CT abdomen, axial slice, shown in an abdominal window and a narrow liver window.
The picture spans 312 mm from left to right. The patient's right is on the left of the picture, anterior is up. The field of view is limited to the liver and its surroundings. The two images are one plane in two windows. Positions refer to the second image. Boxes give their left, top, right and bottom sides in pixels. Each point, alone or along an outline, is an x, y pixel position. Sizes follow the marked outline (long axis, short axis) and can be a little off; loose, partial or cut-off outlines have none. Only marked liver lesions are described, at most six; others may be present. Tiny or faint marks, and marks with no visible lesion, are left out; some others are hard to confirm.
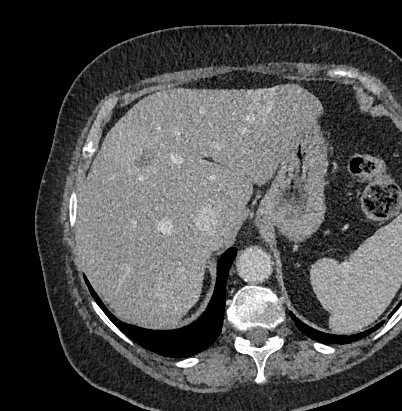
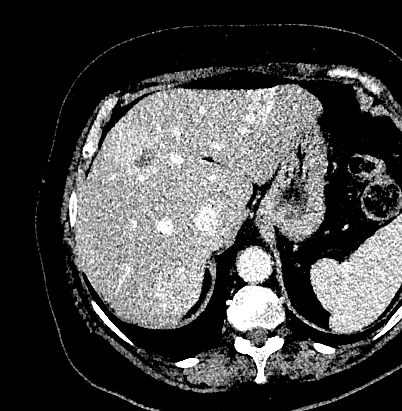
- Findings: This slice shows an ovoid hypoattenuating focal lesion in the liver, about 17 x 11 mm.
- Appearance: It measures about 40 HU against about 85 HU in the liver around it.
- Position: It lies within left=135, top=150, right=153, bottom=167.
- Impression: Ovoid hypoattenuating focal lesion in the liver, up to 1.7 cm here.